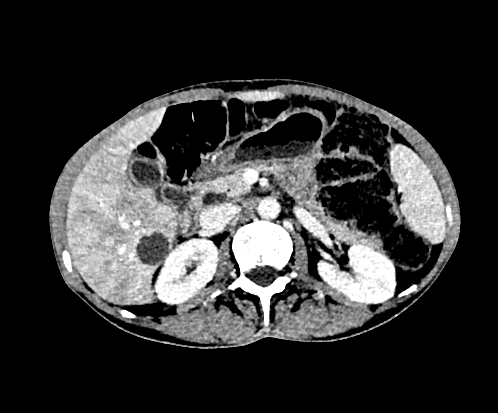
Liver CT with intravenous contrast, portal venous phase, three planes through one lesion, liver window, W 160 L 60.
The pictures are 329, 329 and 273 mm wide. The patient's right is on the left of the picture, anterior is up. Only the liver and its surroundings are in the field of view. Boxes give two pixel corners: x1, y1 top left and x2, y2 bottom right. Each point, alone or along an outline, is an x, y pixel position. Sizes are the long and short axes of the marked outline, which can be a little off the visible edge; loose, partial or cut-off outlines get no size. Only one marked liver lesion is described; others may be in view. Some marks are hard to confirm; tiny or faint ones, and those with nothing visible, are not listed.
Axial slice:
A rounded hypoattenuating lesion is seen in the right lobe; it measures about 22 by 20 mm on this slice. It is hypoattenuating to the liver parenchyma by about 75 HU (25 versus 100 HU). It is well circumscribed. Position: x1=137 y1=233 x2=168 y2=264.
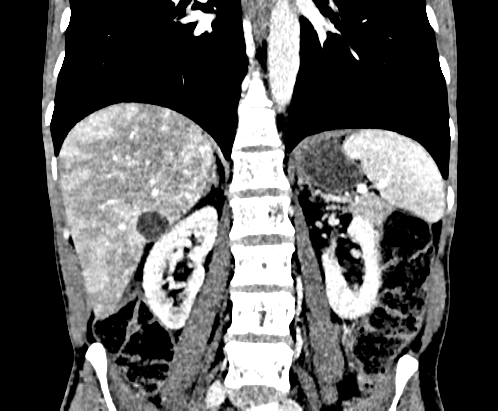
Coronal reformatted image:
21 by 18 mm. Position: x1=137 y1=212 x2=168 y2=238.
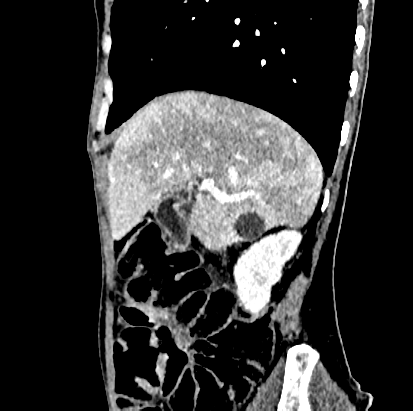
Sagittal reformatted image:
20 by 18 mm. Position: x1=234 y1=212 x2=264 y2=238.
Impression: The lesion spans 21 mm transverse, 21 mm anteroposterior and 18 mm craniocaudal, volume about 4.1 mL.